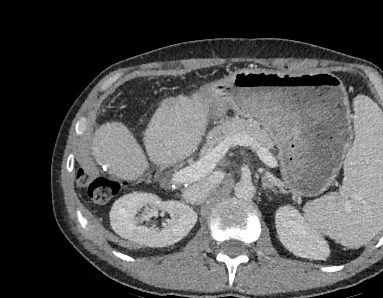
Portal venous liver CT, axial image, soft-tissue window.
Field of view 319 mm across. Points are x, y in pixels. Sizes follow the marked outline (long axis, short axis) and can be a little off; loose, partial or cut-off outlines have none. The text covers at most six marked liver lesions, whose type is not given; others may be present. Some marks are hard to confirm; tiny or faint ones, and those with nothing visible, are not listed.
FINDINGS: Hypoattenuating focal lesion in the liver. This slice passes near its lower end. Position: (169, 105).
Impression: Hypoattenuating focal lesion in the liver on this slice.